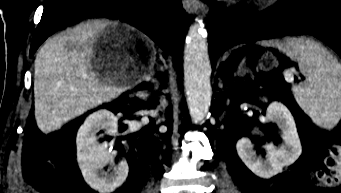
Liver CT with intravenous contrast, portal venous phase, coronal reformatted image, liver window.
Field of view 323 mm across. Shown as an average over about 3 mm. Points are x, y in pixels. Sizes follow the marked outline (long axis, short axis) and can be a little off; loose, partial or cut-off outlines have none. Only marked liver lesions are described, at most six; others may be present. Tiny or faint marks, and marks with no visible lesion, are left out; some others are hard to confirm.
This plane shows a rounded hypoattenuating lesion mostly in the right hepatic lobe, subcapsular, about 6.5 x 6.4 cm. It measures about 30 HU against about 90 HU in the liver around it. It is heterogeneous.